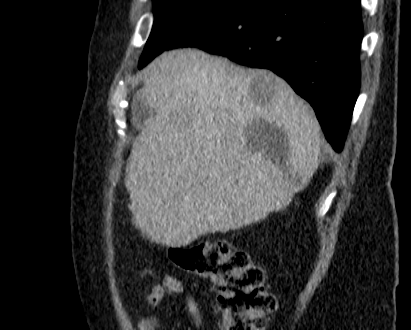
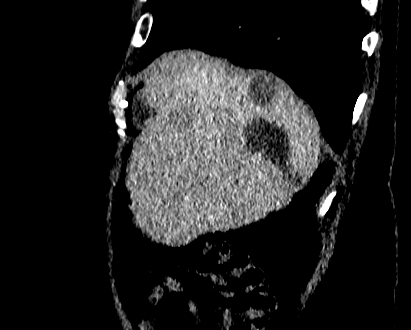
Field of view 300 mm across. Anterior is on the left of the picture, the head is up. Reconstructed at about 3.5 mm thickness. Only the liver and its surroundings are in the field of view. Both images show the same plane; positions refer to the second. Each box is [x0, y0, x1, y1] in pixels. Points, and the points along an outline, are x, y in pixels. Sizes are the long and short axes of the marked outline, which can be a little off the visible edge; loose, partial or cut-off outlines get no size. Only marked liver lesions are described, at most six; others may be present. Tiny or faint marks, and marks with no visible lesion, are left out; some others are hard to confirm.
CT abdomen, sagittal reconstruction, soft-tissue window, then liver window.
Description: At least two marked liver lesions are seen on this plane. (1) Hypoattenuating lesion, 60 x 29 mm overall, in the right liver lobe, posteriorly, outline 259,116 269,122 274,122 286,134 289,145 288,163 290,170 297,172 302,178 300,185 292,185 285,172 274,163 267,161 259,152 247,150 244,135 245,127 251,120. (2) 27 x 20 mm oval hypoattenuating lesion in the right liver lobe, posteriorly, abutting the liver capsule, within [249, 71, 276, 106]. Lesion 1 is hypoattenuating to the liver parenchyma by about 60 HU (20 versus 80 HU). Its outline is notched, as when neighboring lesions touch.
Impression: Multiple liver lesions in the right lobe, up to 6.0 cm here.